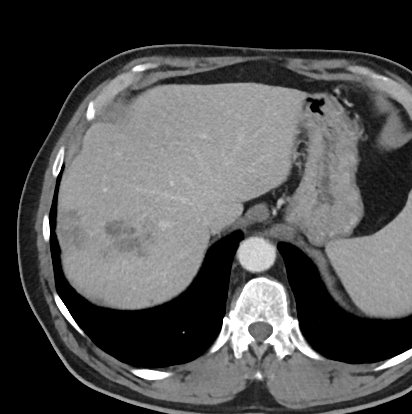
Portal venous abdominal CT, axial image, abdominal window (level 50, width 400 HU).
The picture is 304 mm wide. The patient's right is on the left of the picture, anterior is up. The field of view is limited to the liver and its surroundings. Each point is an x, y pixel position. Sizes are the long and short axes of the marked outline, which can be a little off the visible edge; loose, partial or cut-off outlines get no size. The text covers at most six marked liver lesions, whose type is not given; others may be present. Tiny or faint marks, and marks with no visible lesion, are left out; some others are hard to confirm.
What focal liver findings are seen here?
This slice shows three marked areas, which belong to two liver lesions. (1) Poorly enhancing, hypoattenuating lesion in the right liver lobe, 42 by 32 mm overall, at (126, 238). (2a) Hypoattenuating part in the right liver lobe, at (72, 234). This slice passes near its upper end. (2b) Poorly enhancing, hypoattenuating part, in the right liver lobe, at (70, 216). This slice passes near its upper end.
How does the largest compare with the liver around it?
Lesion 1's attenuation is about 55 HU; the adjacent liver is about 95 HU. It could be a cluster of lesions or two adjacent lesions that have merged.